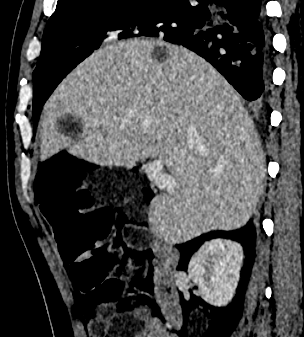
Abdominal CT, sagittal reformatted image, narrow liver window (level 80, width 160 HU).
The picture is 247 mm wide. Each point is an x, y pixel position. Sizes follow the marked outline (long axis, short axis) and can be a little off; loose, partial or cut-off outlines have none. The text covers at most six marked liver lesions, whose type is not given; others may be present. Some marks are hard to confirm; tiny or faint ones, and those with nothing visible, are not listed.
- Findings: Two marked liver lesions are seen on this plane. (1) Hypoattenuating focal lesion, 2.3 x 2.0 cm, in the liver, at (71, 126). (2) Rounded hypoattenuating lesion, 1.5 x 1.4 cm, in the right lobe, at (159, 53).
- Appearance: Lesion 1's attenuation is about 40 HU; the adjacent liver is about 90 HU.
- Impression: Multiple liver lesions, up to 2.3 cm here.